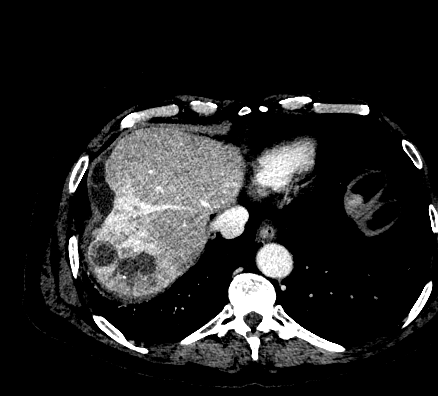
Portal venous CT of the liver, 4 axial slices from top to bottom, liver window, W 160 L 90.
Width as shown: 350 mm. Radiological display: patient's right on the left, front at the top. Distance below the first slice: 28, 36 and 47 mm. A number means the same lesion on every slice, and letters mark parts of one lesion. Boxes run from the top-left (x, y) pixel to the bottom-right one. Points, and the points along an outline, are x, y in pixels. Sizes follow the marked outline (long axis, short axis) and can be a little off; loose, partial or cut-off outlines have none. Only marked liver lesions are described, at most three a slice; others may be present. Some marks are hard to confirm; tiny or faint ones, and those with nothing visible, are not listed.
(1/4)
(1) A lobulated hypoattenuating, poorly enhancing mass is seen in the right liver lobe, posteriorly. It is hypoattenuating to the liver parenchyma by about 55 HU (55 versus 110 HU). Its outline is notched, as when neighboring lesions touch. It lies at (139, 270).
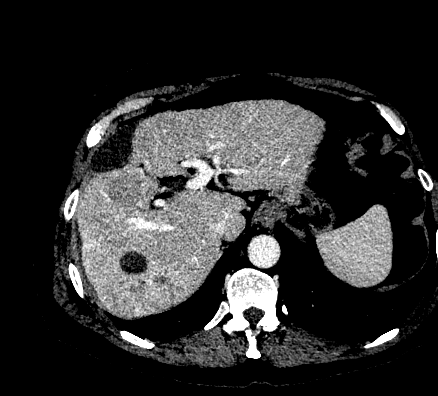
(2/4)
This slice shows two marked liver lesions. (2) Rounded slightly hypoattenuating lesion, 2.9 x 2.7 cm, in the right hepatic lobe, within (108, 175) to (142, 206). (3) Rounded hypoattenuating lesion, 2.2 x 1.8 cm, in the right liver lobe, posteriorly, within (121, 252) to (146, 273). Lesion 2 is hypoattenuating to the liver parenchyma by about 15 HU (90 versus 105 HU).
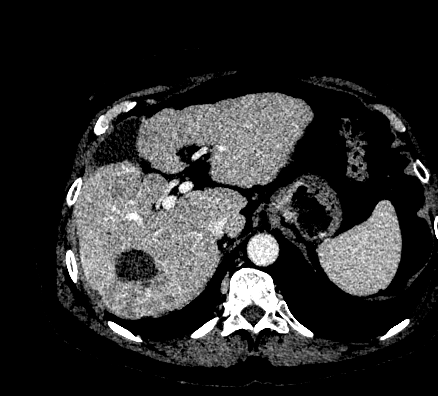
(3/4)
Two focal liver lesions are marked on this slice. (3) Hypoattenuating lesion, 3.4 x 2.7 cm, in the right hepatic lobe, toward the back, within (116, 249) to (157, 283). (2) Slightly hypoattenuating lesion, 2.5 x 2.0 cm, in the right lobe, within (110, 176) to (138, 198). Lesion 3 is hypoattenuating to the liver parenchyma by about 75 HU (30 versus 105 HU). It is well defined.
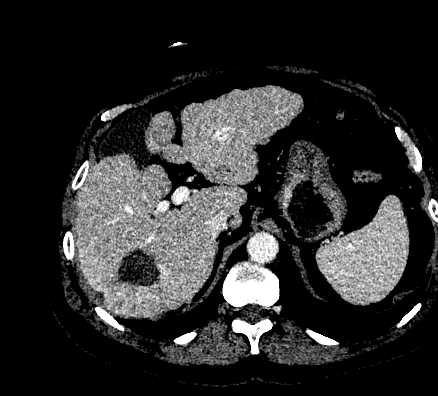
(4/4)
(3) There is a round hypoattenuating lesion in the right liver lobe, posteriorly, measuring about 3.3 x 2.9 cm. It is hypoattenuating to the liver parenchyma by about 75 HU (30 versus 105 HU). It is well defined. Its bounding box is (118, 249) to (158, 284).
Conclusion: These slices show three marked liver lesions in the right lobe.